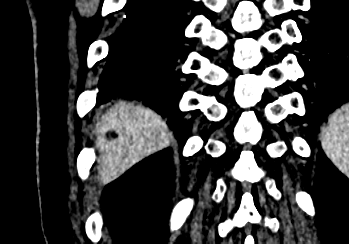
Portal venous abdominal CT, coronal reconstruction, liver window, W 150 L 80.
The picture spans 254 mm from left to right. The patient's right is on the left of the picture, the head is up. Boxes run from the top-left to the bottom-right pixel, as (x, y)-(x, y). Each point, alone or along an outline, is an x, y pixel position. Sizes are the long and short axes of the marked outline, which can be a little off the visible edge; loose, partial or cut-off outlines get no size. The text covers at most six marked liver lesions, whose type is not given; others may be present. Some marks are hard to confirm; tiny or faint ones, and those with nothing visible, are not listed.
There is an ovoid hypoattenuating focal lesion in the right liver lobe, measuring about 10 x 7 mm. It is hypoattenuating to the liver parenchyma by about 80 HU (20 versus 100 HU). It is well circumscribed. Its edge follows (108, 131) (116, 132) (117, 137) (113, 139) (107, 139) (105, 137) (105, 134).